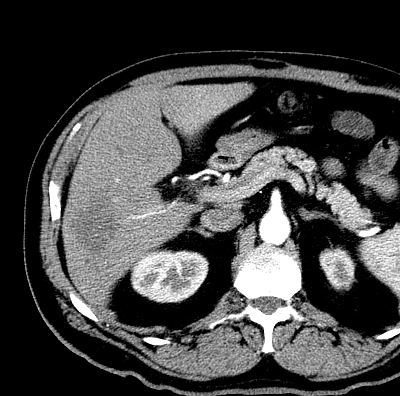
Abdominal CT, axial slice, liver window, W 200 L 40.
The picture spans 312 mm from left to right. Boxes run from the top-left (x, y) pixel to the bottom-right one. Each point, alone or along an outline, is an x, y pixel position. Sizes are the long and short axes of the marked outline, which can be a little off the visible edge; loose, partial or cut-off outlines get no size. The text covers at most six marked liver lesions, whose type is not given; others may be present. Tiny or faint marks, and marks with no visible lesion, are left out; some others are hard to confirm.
A faintly hypoattenuating mass is seen in the right liver lobe; it measures about 49 x 39 mm on this slice. It is hypoattenuating to the liver parenchyma by about 15 HU (45 versus 60 HU). Outline: 97,196 105,197 109,201 111,209 117,219 119,226 113,238 109,242 106,251 100,256 92,257 77,243 69,224 75,211.